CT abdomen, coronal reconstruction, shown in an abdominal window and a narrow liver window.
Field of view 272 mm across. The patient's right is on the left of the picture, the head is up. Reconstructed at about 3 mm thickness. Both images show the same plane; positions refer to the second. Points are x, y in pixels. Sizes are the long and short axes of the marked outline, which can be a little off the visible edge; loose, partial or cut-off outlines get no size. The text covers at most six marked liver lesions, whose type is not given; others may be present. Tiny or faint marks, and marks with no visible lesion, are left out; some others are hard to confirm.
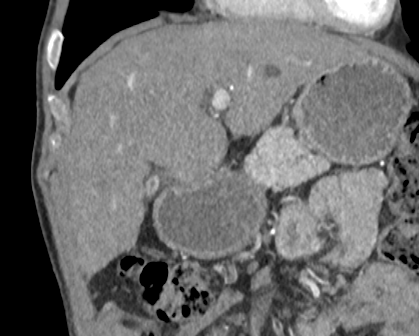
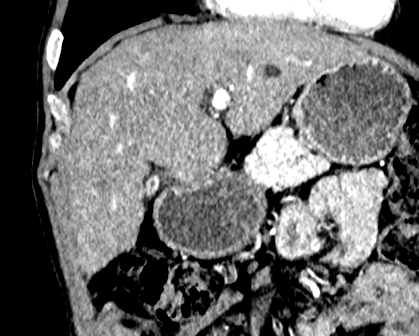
Hypoattenuating focal lesion in the left hepatic lobe, about 12 x 10 mm. Its attenuation is about 10 HU; the adjacent liver is about 70 HU. Its margin is well defined. It lies at (270, 71).